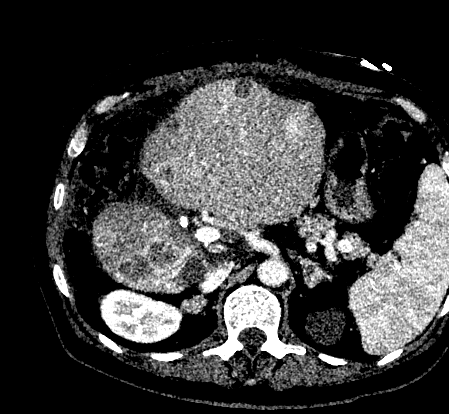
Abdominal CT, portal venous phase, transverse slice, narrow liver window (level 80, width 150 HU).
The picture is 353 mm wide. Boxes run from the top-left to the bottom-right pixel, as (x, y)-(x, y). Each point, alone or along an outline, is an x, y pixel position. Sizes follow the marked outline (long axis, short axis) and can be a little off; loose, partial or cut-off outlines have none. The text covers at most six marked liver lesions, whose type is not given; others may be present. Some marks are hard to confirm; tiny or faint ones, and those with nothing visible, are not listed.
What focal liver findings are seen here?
Four marked liver lesions are seen on this slice. (1) Large hypoattenuating mass mainly in the right lobe, subcapsular, at (135, 247). It is larger on the slices above. (2) Poorly enhancing, hypoattenuating focal lesion, 1.5 x 1.4 cm, in the left hepatic lobe, within (235, 79)-(251, 96). (3) Round poorly enhancing, hypoattenuating focal lesion, 1.2 x 1.1 cm, in the liver, within (166, 119)-(179, 133). (4) 1.0 x 0.9 cm rounded hypoattenuating lesion in the liver, within (160, 167)-(172, 179).
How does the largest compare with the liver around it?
Lesion 1's attenuation is about 80 HU; the adjacent liver is about 100 HU. It shows heterogeneous contrast enhancement, from about 45 to 120 HU.